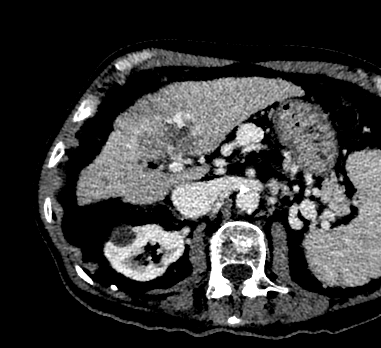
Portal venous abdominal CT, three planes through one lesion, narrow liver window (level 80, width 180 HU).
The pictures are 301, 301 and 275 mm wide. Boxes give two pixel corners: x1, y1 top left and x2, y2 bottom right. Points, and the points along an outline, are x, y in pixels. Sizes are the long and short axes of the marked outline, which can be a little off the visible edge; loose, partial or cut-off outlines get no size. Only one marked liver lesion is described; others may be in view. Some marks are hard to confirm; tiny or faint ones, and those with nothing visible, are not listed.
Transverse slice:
There is a hypoattenuating lesion in the liver, measuring about 45 x 30 mm. It measures about 75 HU against about 95 HU in the liver around it. Its outline runs through 161,123 170,123 175,124 179,127 186,127 193,138 193,147 186,152 170,153 159,160 147,159 139,145 138,137 144,131 151,130.
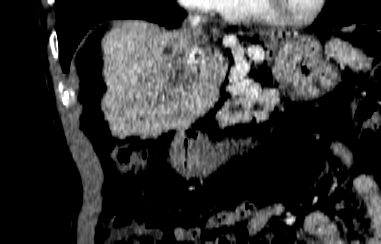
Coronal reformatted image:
Position: (161, 87).
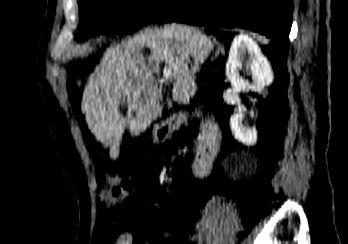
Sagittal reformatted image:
Position: (140, 90).
IMPRESSION: Hypoattenuating lesion in the liver.